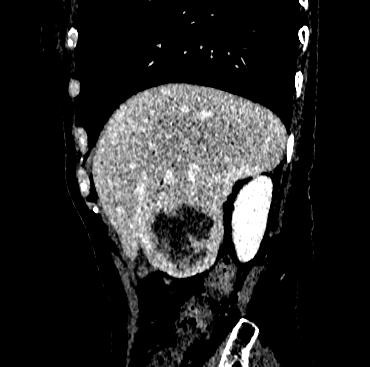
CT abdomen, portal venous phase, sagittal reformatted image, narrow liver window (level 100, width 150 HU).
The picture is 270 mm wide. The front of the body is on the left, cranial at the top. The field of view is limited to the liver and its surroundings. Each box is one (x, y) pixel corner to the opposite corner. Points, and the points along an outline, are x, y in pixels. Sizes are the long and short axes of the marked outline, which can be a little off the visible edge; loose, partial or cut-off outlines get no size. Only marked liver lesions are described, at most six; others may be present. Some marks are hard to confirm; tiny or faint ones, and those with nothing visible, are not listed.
Description: A hypoattenuating lesion is seen in the right hepatic lobe. It measures about 55 HU against about 120 HU in the liver around it. It enhances only in part. It is well circumscribed. It lies at (179, 237).
Impression: Hypoattenuating lesion in the right hepatic lobe.